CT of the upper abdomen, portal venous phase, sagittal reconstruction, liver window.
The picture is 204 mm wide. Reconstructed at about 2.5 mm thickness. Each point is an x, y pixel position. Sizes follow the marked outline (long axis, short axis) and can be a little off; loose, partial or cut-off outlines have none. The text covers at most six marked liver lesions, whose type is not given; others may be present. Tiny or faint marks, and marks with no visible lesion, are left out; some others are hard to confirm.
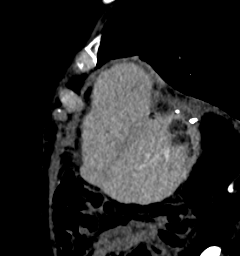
A hypoattenuating lesion is seen in the liver. It measures about 30 HU against about 90 HU in the liver around it. Its outline is notched, as when neighboring lesions touch. It is well defined. Location on the image: (179, 134).